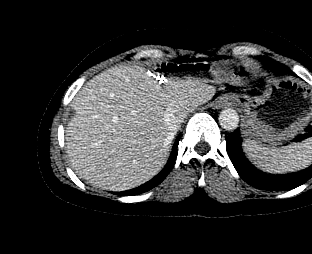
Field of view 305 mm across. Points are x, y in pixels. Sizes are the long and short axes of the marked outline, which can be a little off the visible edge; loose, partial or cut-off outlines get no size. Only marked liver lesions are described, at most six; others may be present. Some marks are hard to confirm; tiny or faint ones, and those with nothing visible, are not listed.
CT of the liver, portal venous phase, axial image, liver window, W 180 L 80.
FINDINGS: This slice shows a hypoattenuating, poorly enhancing lesion in the right hepatic lobe, about 10 by 8 mm. It measures about 50 HU against about 105 HU in the liver around it. Location on the image: (70, 112).
Conclusion: Hypoattenuating, poorly enhancing lesion, 1.0 cm, in the right hepatic lobe.